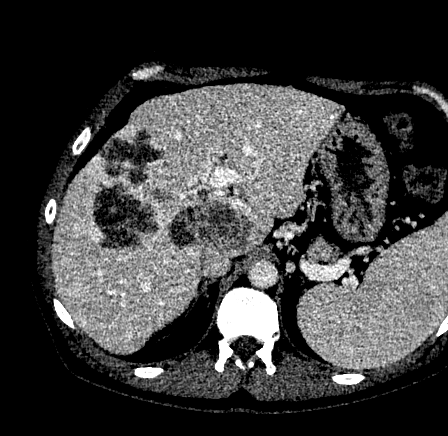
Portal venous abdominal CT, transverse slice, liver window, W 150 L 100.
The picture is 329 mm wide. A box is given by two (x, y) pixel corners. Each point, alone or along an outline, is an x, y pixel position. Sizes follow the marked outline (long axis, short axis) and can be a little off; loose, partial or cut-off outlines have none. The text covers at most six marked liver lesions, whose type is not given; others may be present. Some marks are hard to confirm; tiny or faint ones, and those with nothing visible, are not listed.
One marked liver lesion appears as two separate parts on this slice. (1a) Large hypoattenuating part, mostly in the right hepatic lobe, at (119, 216). (1b) Hypoattenuating part, 6.1 x 4.1 cm, in the liver, within (170, 190)-(252, 249). Part 1a's attenuation is about 50 HU; the adjacent liver is about 115 HU. It enhances only in part, measuring from about 25 to 90 HU. It could be a cluster of lesions or two adjacent lesions that have merged.